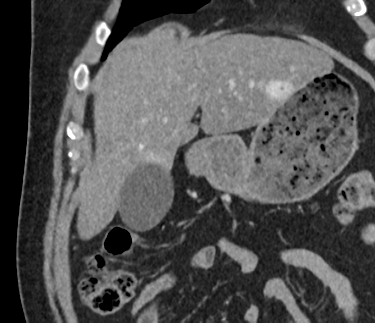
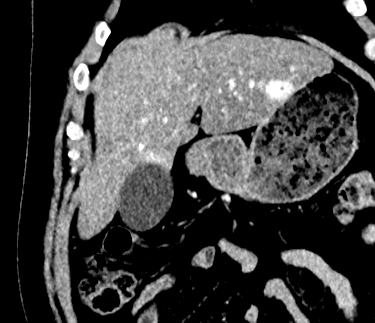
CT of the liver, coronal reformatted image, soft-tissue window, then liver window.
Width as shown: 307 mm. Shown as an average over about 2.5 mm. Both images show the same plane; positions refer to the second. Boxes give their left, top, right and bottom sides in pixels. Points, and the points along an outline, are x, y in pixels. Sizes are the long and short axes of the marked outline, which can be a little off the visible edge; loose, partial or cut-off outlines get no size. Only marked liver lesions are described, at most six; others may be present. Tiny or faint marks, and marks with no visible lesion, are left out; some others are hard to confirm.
Oval hyperattenuating lesion in the left lobe, about 22 x 17 mm. Its attenuation is about 140 HU; the adjacent liver is about 55 HU. Location on the image: left=267, top=79, right=293, bottom=98.